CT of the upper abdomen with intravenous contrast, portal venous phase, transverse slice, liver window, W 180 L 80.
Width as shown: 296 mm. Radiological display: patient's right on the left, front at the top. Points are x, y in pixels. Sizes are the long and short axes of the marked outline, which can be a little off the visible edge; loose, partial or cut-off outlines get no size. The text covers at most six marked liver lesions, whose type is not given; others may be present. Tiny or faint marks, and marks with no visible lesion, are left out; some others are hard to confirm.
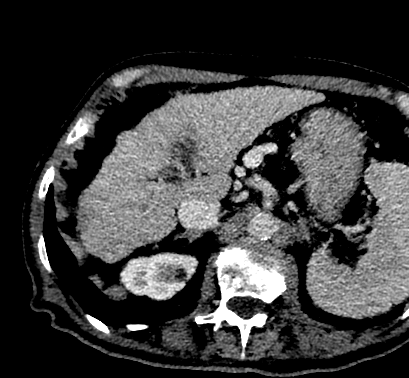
On this image: Poorly enhancing, hypoattenuating lesion in the liver. It measures about 50 HU against about 90 HU in the liver around it. Position: (184, 153).
Impression: Poorly enhancing, hypoattenuating lesion in the liver.